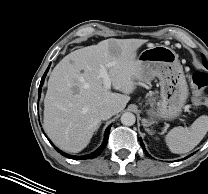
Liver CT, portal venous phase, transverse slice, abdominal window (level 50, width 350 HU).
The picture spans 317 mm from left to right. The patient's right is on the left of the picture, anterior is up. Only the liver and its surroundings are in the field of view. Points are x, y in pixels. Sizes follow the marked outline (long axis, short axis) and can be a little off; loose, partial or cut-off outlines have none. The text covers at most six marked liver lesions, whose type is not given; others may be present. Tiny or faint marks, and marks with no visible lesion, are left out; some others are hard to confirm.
Four marked liver lesions are seen on this slice. (1) Oval hypoattenuating lesion, 29 by 21 mm, in the left lobe, at (114, 49). (2) Hypoattenuating, poorly enhancing focal lesion, 14 by 12 mm, in the right lobe, at (75, 89). (3) Hypoattenuating lesion, 6 mm, in the liver, at (71, 61). (4) 6 mm hypoattenuating lesion in the liver, at (82, 71). Lesions 3 and 4 are too small to characterize. Lesion 1 is hypoattenuating to the liver parenchyma by about 25 HU (70 versus 95 HU).